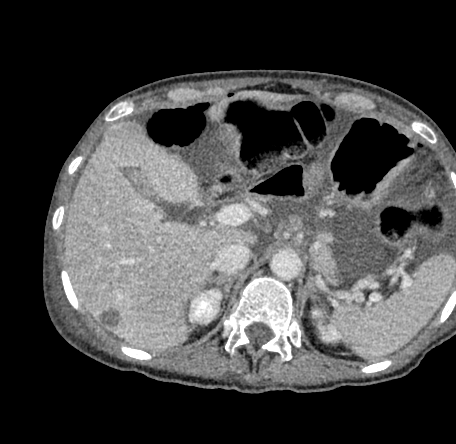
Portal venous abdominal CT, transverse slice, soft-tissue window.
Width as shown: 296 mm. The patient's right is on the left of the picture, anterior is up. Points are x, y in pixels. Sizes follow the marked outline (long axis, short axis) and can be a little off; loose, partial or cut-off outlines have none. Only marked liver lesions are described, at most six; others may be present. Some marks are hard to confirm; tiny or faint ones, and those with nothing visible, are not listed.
This slice shows a hypoattenuating, poorly enhancing focal lesion in the right lobe, toward the back, about 1.4 x 1.2 cm. Its attenuation is about 45 HU; the adjacent liver is about 120 HU. It is well circumscribed. Location on the image: (111, 317).